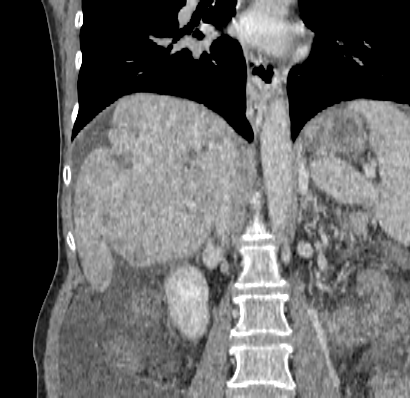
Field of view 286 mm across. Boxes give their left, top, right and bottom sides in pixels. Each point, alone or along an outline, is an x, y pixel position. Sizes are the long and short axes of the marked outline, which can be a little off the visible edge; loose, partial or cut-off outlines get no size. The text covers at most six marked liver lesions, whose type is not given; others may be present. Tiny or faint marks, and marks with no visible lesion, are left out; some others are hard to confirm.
Portal venous liver CT, coronal reformat, soft-tissue window, W 400 L 50.
{"findings": "There are at least four marked areas on this plane; they are parts of at least three liver lesions. (1a) Hypoattenuating part in the right lobe, at (130, 128). Only its margin lies in this plane. (2) Hypoattenuating lesion in the right liver lobe, at (137, 255). (3) Hypoattenuating lesion in the right hepatic lobe, at (119, 241). This plane passes near its edge. (1b) Hypoattenuating part in the right lobe, at (121, 156). Only its margin lies in this plane.", "appearance": "Part 1a measures about 90 HU against about 110 HU in the liver around it.", "impression": "Multiple liver lesions in the right lobe. All are hypoattenuating to the liver."}